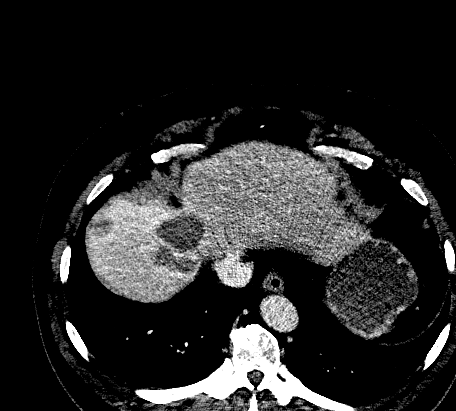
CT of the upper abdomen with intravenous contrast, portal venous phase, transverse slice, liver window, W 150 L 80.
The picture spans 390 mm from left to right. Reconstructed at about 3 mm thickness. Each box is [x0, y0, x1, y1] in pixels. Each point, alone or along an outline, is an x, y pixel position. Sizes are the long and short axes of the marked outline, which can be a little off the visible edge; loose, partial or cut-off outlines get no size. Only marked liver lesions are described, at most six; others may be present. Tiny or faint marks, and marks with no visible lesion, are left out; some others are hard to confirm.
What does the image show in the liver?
Two focal liver lesions are marked on this slice. (1) 5.4 x 4.7 cm poorly enhancing, hypoattenuating lesion in the liver, within [154, 215, 203, 272]. (2) Hypoattenuating lesion, 1.8 x 1.6 cm, in the right lobe, within [92, 218, 112, 235].
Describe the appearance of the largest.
Lesion 1 is hypoattenuating to the liver parenchyma by about 50 HU (50 versus 100 HU).